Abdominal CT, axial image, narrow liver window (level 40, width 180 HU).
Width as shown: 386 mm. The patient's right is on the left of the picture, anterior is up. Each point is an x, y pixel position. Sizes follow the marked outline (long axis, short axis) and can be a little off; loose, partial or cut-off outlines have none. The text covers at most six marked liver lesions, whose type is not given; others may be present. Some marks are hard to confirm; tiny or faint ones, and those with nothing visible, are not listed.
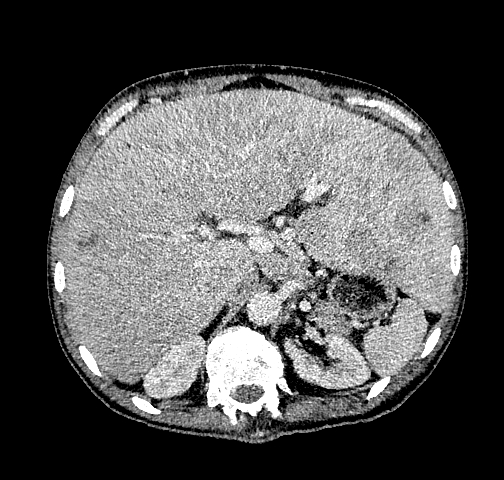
Description: There are at least five marked areas on this slice; they are parts of at least four liver lesions. (1a) Mildly hypoattenuating part, in the left liver lobe, at (361, 246). (2) Round slightly hypoattenuating mass, 3.1 x 3.1 cm, in the left liver lobe, at (414, 216). (1b) Slightly hypoattenuating part, in the left liver lobe, at (313, 228). (3) Ovoid hypoattenuating lesion, 1.8 x 1.1 cm, in the right hepatic lobe, at (88, 241). (4) Slightly hypoattenuating focal lesion, in the left liver lobe, at (326, 135). Part 1a measures about 60 HU against about 70 HU in the liver around it.
Conclusion: Multiple liver lesions in both lobes. All are hypoattenuating to the liver.